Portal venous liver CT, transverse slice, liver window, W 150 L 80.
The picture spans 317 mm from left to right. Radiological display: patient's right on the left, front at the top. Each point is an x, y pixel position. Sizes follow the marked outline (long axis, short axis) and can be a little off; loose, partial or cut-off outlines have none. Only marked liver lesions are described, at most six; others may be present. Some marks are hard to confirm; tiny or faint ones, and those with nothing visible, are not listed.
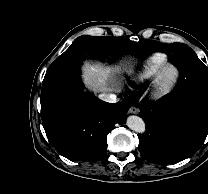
Rounded hypoattenuating lesion mostly in the left hepatic lobe, about 32 by 31 mm. It is hypoattenuating to the liver parenchyma by about 25 HU (60 versus 85 HU).